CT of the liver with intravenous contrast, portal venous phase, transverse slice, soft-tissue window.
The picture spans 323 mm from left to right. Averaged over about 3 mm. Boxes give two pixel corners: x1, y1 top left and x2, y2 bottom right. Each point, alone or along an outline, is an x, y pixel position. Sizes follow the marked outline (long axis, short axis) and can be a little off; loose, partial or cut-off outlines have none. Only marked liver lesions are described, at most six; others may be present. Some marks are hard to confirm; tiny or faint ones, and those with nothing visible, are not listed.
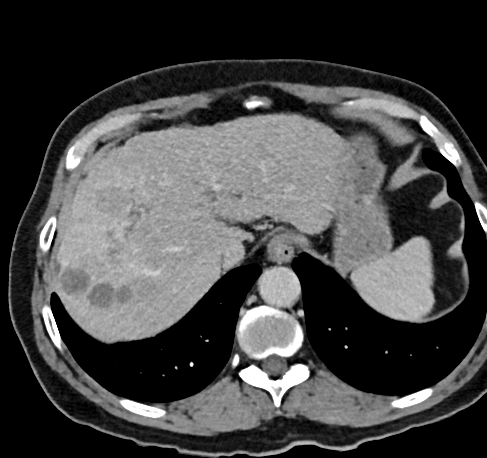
Three focal liver lesions are marked on this slice. (1) Poorly enhancing, hypoattenuating mass, 49 by 18 mm overall, in the right lobe, outline 68,268 83,270 88,275 90,287 102,283 107,283 114,287 125,285 130,289 131,295 126,301 116,302 109,307 95,306 91,304 86,292 70,294 62,289 60,278 62,273. (2) 23 by 20 mm rounded hypoattenuating lesion in the right hepatic lobe, outline 106,187 118,187 128,195 129,202 121,213 111,215 101,211 98,208 96,202 97,191. (3) Hypoattenuating focal lesion in the right hepatic lobe, at (113, 253). This slice passes near its upper end. Lesion 1 measures about 45 HU against about 100 HU in the liver around it. It could be a cluster of lesions or two adjacent lesions that have merged.